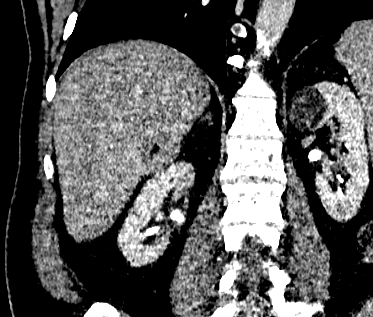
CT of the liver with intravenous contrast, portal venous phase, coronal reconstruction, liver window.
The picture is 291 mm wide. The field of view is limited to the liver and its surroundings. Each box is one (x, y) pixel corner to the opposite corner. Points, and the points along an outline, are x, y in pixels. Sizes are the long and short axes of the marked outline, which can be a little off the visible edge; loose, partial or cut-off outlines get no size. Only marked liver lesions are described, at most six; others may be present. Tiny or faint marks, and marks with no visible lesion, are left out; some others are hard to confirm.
Description: There is a hypoattenuating lesion in the right lobe. It is hypoattenuating to the liver parenchyma by about 20 HU (60 versus 80 HU). It is heterogeneous, ranging from about -40 to 95 HU. It lies at (154, 155).
Conclusion: Hypoattenuating lesion in the right lobe on this plane.